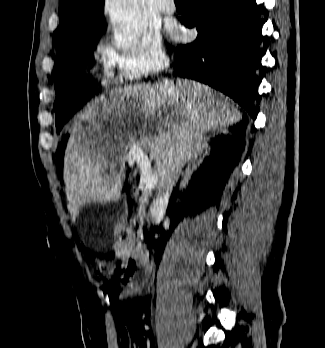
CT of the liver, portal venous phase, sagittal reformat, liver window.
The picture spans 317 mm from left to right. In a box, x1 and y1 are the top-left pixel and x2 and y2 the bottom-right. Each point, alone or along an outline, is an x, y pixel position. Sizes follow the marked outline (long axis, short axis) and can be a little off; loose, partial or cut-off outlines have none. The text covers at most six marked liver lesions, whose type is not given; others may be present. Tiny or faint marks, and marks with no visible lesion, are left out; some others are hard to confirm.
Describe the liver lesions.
There is a large lobulated hypoattenuating, poorly enhancing lesion in the liver.
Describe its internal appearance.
Its attenuation is about 60 HU; the adjacent liver is about 90 HU. Its outline is notched, as when neighboring lesions touch.
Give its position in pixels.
Position: (122, 116).